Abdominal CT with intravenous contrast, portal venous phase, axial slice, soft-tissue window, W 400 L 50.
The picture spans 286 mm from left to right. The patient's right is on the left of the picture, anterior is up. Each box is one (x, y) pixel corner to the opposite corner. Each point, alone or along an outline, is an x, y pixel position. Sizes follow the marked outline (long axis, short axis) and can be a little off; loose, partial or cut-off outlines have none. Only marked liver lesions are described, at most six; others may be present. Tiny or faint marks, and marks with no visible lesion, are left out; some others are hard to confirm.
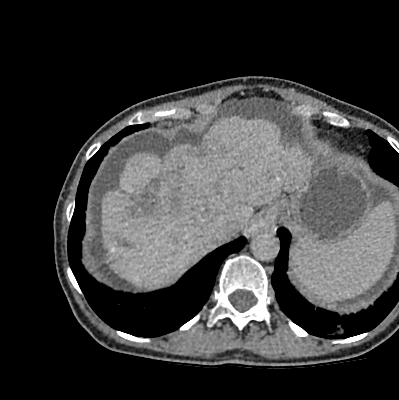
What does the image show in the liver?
This slice shows at least two marked liver lesions. (1) Hypoattenuating mass lesion, mainly in the right lobe, at (157, 191). (2) Hypoattenuating, poorly enhancing lesion in the liver, at (201, 148).
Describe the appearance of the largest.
Lesion 1's attenuation is about 70 HU; the adjacent liver is about 90 HU. It enhances only in part, measuring from about 35 to 105 HU.